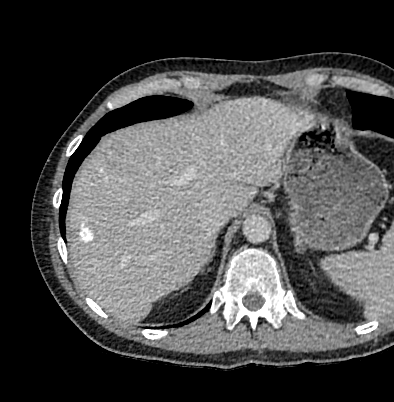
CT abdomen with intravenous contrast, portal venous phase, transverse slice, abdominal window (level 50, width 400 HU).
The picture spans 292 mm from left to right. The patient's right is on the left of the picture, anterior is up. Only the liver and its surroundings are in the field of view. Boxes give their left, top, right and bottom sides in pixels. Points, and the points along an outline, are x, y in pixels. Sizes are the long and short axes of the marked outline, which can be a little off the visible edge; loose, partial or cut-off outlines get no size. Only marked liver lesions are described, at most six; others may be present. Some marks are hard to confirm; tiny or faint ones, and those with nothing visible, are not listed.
Markedly hyperattenuating focal lesion in the right lobe, about 1.1 x 1.0 cm. A markedly hyperattenuating focus of over 300 HU lies within it at (88, 237). Position: left=79, top=228, right=93, bottom=241.